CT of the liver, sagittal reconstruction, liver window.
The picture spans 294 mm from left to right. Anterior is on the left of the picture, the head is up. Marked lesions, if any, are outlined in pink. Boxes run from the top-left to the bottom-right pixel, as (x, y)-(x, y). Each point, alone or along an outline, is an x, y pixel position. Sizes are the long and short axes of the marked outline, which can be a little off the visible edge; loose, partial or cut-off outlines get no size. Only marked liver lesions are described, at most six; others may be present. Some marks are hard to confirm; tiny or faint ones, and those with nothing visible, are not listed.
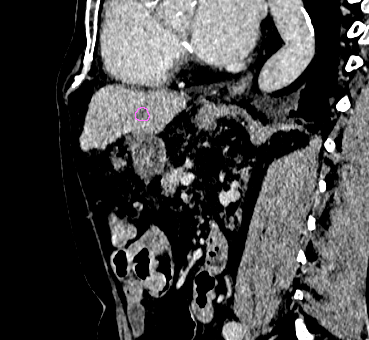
A rounded hypoattenuating focal lesion is seen in the left lobe; it measures about 1.0 x 1.0 cm on this plane. It measures about 40 HU against about 70 HU in the liver around it.